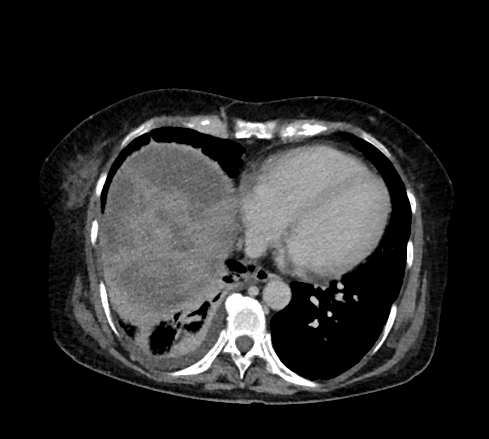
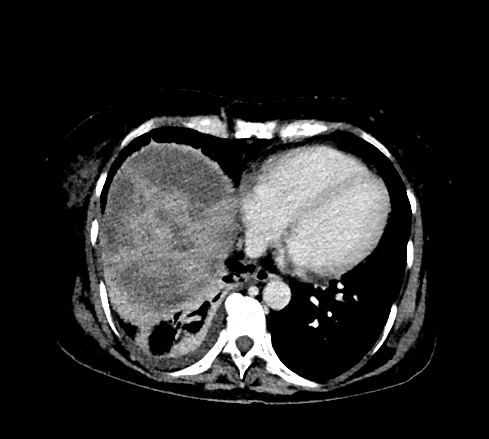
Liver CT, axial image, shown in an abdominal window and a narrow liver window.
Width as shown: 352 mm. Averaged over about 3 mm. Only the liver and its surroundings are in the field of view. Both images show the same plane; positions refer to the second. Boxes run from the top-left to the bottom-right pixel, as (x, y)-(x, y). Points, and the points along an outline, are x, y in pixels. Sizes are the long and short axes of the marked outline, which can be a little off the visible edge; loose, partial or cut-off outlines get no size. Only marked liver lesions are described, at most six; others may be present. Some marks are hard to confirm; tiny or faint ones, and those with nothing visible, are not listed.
FINDINGS: This slice shows two marked areas that join into one lesion outside it. (1a) Large hypoattenuating part, in the liver, at (158, 285). (1b) Mildly hypoattenuating part, in the liver, at (220, 236). Part 1a is hypoattenuating to the liver parenchyma by about 30 HU (35 versus 65 HU). Its outline is notched, as when neighboring lesions touch.